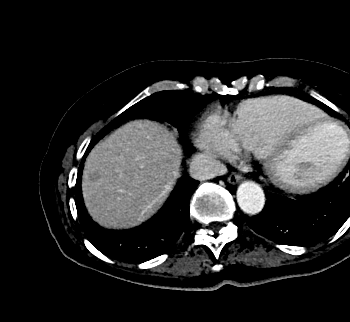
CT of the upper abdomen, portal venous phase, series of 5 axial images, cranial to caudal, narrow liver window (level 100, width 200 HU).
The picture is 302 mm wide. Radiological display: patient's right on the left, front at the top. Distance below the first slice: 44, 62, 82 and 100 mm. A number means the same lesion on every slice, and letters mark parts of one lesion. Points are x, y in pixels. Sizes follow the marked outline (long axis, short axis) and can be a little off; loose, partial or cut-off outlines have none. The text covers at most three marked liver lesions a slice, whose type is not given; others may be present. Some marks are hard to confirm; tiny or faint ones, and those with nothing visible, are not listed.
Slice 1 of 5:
(1) This slice shows a faintly hypoattenuating focal lesion in the right lobe. Location on the image: (94, 175).
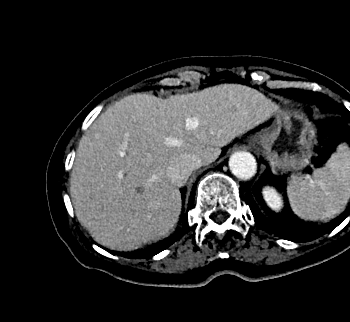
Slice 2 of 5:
(2) This slice shows a hypoattenuating lesion in the right liver lobe, about 7 mm. It lies at (139, 190).
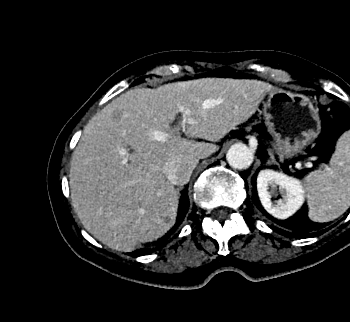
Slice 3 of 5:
This slice shows two marked liver lesions. (3) Hypoattenuating focal lesion, 9 mm, in the right hepatic lobe, toward the front, at (116, 115). (4) Hypoattenuating focal lesion, in the right lobe, posteriorly, at (167, 219). At this size, lesion 3 is too small to characterize.
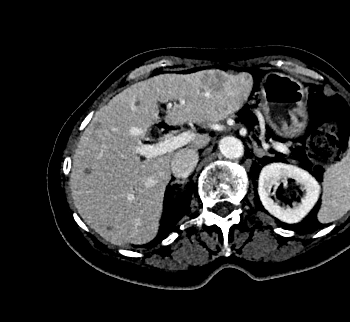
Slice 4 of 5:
At least four marked liver lesions are seen on this slice. (5) Hypoattenuating lesion, 22 x 17 mm, in the left lobe, at (215, 81). (6) Hypoattenuating lesion, 6 mm, in the right hepatic lobe, at (87, 171). (7) 4 mm hypoattenuating focal lesion in the right lobe, at (97, 125). At this size, lesions 6 and 7 are too small to characterize. Lesion 5 measures about 105 HU against about 125 HU in the liver around it.
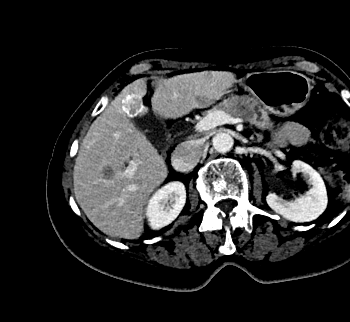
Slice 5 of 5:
Two marked liver lesions are seen on this slice. (8) Almost isoattenuating lesion, in the right lobe, toward the front, at (132, 104). (9) 12 x 11 mm hypoattenuating lesion in the right hepatic lobe, at (108, 173).
IMPRESSION: More than 15 liver lesions are marked in the scan in both lobes. The largest is 2.5 x 1.8 x 2.4 cm in extent (transverse x anteroposterior x craniocaudal), about 4.4 mL.